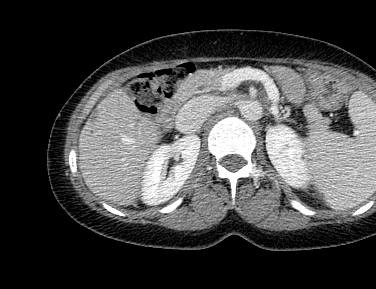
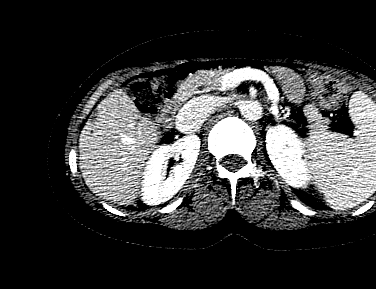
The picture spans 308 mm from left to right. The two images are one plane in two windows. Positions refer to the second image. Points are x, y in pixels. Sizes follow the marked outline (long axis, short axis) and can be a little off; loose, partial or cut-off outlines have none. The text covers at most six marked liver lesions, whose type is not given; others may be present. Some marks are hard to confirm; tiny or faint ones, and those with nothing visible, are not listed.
Portal venous liver CT, transverse slice, soft-tissue window, then liver window.
A hypoattenuating lesion is seen in the right lobe. Position: (95, 114).